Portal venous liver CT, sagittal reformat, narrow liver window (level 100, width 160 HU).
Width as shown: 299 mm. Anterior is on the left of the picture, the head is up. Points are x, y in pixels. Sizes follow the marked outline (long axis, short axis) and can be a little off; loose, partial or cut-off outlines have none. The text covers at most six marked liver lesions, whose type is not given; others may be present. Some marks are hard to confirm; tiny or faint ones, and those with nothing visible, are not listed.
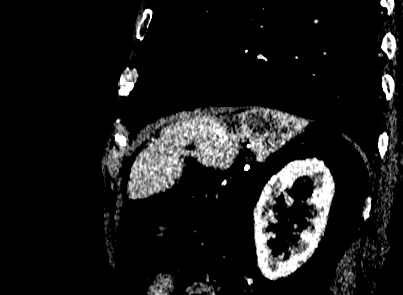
On this image: Two marked liver lesions are seen on this plane. (1) Hypoattenuating mass in the liver, at (264, 125). (2) 0.7 cm hypoattenuating focal lesion in the liver, at (189, 147). Lesion 2 is too small to characterize. Lesion 1's attenuation is about 65 HU; the adjacent liver is about 120 HU. It is partially enhancing, ranging from about 35 to 115 HU.
Impression: Multiple liver lesions.